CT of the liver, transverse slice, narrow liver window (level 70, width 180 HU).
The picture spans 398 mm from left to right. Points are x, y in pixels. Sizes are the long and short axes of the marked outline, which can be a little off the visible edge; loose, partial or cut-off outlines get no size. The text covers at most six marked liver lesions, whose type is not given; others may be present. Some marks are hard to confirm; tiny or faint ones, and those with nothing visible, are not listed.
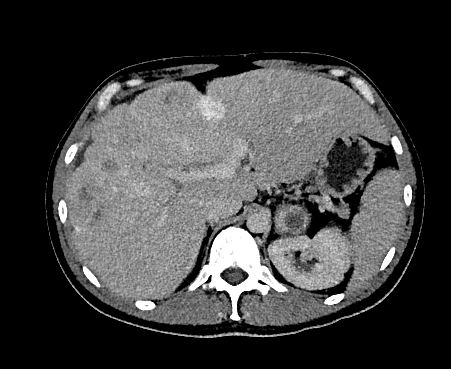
At least three marked liver lesions are seen on this slice. (1) Nearly isoattenuating lesion, in the right hepatic lobe, at (88, 187). It is larger on the slices above. (2) Slightly hypoattenuating lesion, in the liver, at (173, 97). It is larger on the slices below. (3) Hyperattenuating focal lesion in the left lobe, at (212, 111).